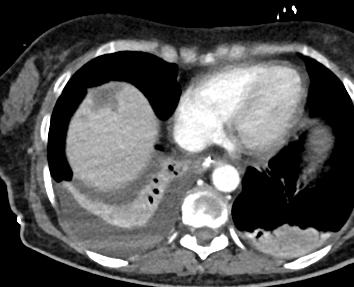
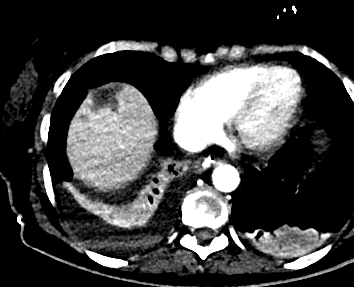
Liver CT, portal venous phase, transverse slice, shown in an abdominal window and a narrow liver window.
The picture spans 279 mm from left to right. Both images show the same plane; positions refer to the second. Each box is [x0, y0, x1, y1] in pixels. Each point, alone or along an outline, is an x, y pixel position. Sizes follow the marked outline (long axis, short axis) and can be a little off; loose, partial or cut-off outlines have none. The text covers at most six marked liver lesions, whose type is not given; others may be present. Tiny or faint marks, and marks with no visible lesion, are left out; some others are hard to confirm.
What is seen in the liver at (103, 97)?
Poorly enhancing, hypoattenuating lesion in the right hepatic lobe, anteriorly, subcapsular, about 2.7 x 2.2 cm. It measures about 55 HU against about 125 HU in the liver around it.
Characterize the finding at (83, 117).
Hypoattenuating focal lesion in the right liver lobe, about 0.5 cm. At this size it is too small to characterize.